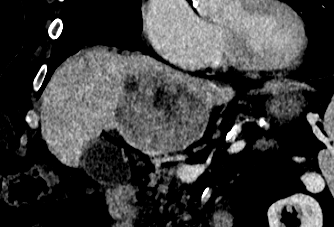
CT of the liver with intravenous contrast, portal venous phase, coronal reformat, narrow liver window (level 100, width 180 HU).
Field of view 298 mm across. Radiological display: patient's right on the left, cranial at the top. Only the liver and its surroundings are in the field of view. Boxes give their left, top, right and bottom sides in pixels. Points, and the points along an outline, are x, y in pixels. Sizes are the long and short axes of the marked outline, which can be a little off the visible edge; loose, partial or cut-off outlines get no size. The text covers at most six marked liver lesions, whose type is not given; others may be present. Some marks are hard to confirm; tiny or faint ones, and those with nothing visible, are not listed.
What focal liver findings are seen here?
A hypoattenuating mass lesion is seen in the liver, abutting the liver capsule; it measures about 85 x 78 mm on this plane.
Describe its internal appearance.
It measures about 75 HU against about 100 HU in the liver around it. It enhances only in part, measuring from about 35 to 95 HU.
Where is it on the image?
Outline: (146, 69) (160, 69) (175, 80) (185, 83) (190, 89) (199, 93) (208, 106) (208, 117) (201, 135) (182, 149) (170, 151) (167, 154) (144, 151) (126, 141) (117, 127) (115, 120) (115, 110) (120, 97) (124, 92) (124, 81) (128, 76) (134, 75) (140, 71) (145, 71).